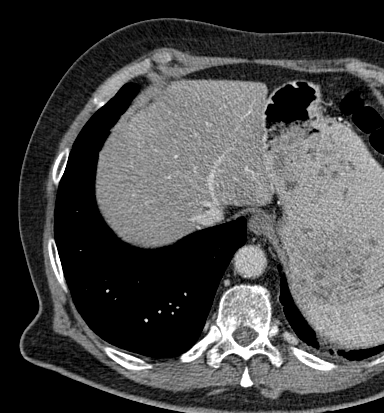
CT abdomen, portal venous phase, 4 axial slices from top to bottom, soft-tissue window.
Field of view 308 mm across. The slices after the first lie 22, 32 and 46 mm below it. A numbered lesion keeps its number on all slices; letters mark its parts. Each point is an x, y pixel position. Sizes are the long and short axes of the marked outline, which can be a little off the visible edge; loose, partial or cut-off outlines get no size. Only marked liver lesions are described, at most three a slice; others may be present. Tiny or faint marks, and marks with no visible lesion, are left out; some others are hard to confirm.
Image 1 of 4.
No marked lesion here.
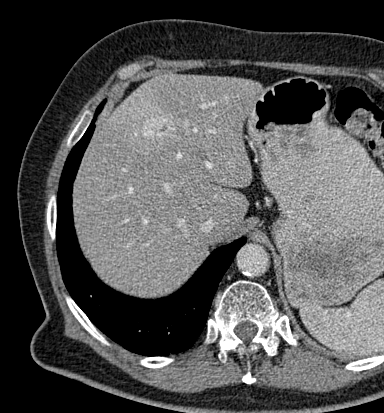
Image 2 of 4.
(1) This slice shows a hyperattenuating lesion in the liver. It is larger on the slices below. Its attenuation is about 130 HU; the adjacent liver is about 100 HU. Position: (151, 128).
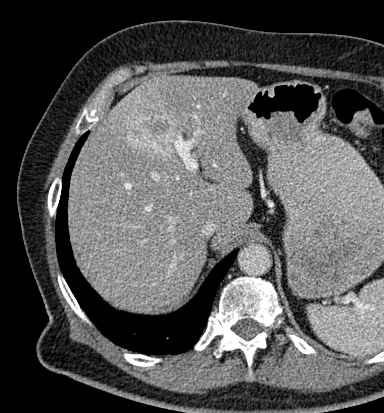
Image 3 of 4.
(1) This slice shows a mass lesion with heterogeneous contrast enhancement in the liver. Its values run from about 65 to 150 HU. Position: (149, 133).
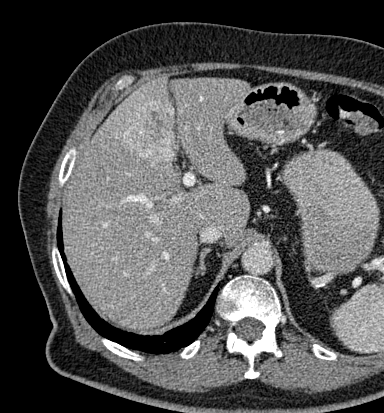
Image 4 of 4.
(1) There is a heterogeneously enhancing lesion in the liver, measuring about 46 by 40 mm. It ranges from about 65 to 145 HU.
Conclusion: One liver lesion is marked in the scan.